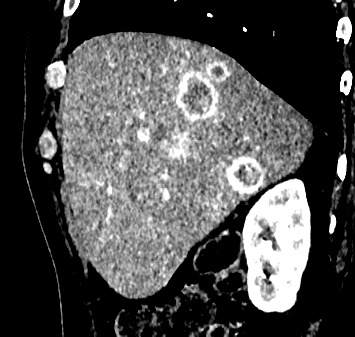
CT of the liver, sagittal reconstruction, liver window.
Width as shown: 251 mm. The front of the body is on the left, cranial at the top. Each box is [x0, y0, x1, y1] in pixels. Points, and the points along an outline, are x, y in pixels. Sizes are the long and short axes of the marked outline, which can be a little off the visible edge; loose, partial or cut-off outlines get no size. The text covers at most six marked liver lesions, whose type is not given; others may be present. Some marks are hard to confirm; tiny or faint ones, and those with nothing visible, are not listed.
This plane shows three marked liver lesions. (1) Hypoattenuating lesion, in the right hepatic lobe, at (197, 99). Only its margin lies in this plane. (2) Slightly hyperattenuating lesion in the right liver lobe, posteriorly, at (247, 175). (3) Hypoattenuating focal lesion, in the right hepatic lobe, at (217, 70). Lesion 1 is hypoattenuating to the liver parenchyma by about 40 HU (60 versus 100 HU). It is heterogeneous, ranging from about 35 to 95 HU.